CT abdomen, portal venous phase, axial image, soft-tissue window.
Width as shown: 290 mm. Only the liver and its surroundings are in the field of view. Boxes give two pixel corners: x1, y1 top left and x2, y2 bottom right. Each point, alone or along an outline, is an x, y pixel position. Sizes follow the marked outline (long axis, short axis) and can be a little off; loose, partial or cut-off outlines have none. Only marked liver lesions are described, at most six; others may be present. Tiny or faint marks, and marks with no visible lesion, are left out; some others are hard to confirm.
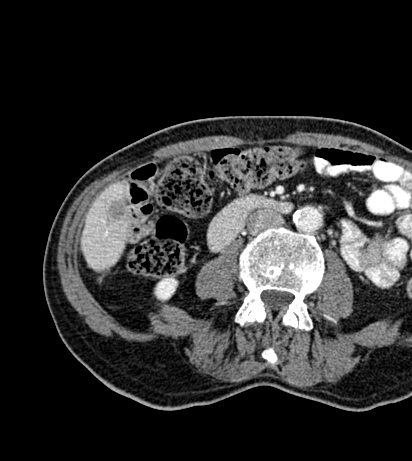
Rounded hypoattenuating lesion in the right lobe, about 1.4 x 1.2 cm. It is hypoattenuating to the liver parenchyma by about 60 HU (65 versus 125 HU). Its bounding box is x1=108 y1=201 x2=125 y2=218.